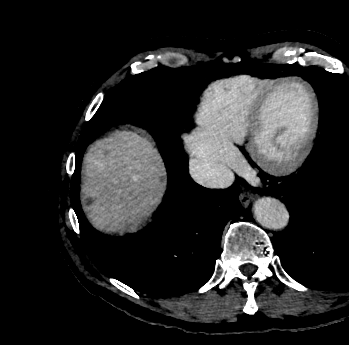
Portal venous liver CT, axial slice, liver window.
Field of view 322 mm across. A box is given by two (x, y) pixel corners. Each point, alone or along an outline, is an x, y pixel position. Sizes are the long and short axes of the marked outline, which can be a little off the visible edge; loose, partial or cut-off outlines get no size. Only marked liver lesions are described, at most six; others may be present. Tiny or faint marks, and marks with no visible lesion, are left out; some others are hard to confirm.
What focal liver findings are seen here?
There is a hypoattenuating lesion in the right lobe, measuring about 9 mm. At this size it is too small to characterize.
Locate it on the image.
Outline: (87, 197) (91, 197) (93, 199) (93, 202) (89, 205) (86, 204) (84, 201).